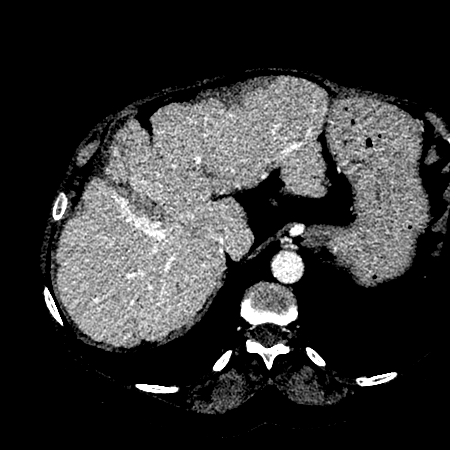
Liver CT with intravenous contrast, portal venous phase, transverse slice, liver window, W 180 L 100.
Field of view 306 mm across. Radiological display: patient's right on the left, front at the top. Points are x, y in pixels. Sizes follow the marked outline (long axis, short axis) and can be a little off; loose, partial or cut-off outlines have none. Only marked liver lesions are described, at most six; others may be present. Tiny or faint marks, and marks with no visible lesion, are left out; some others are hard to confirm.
This slice shows a hypoattenuating focal lesion in the left lobe, subcapsular. It is hypoattenuating to the liver parenchyma by about 40 HU (75 versus 115 HU). Location on the image: (263, 82).